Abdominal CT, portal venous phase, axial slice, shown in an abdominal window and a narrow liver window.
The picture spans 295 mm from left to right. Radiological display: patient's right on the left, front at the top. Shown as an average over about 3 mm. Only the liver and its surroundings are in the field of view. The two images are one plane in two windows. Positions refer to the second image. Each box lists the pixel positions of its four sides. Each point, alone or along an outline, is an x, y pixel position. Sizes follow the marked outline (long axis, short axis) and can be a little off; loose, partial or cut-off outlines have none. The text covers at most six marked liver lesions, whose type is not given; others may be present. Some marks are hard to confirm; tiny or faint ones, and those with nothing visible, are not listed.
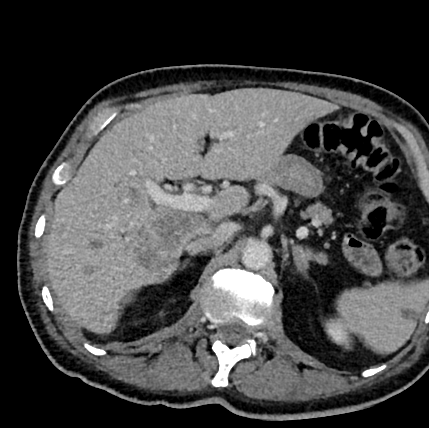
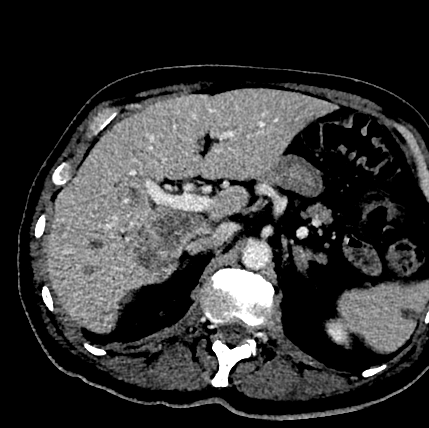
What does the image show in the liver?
Four focal liver lesions are marked on this slice. (1) 50 x 38 mm oval hypoattenuating lesion mainly in the right lobe, outline (159, 207) (169, 207) (180, 211) (190, 216) (196, 222) (196, 227) (193, 234) (179, 250) (174, 265) (163, 274) (147, 269) (136, 261) (133, 240) (133, 234) (136, 227) (153, 209). (2) Hypoattenuating lesion, 9 x 7 mm, in the right liver lobe, outline (95, 239) (101, 242) (100, 247) (94, 248) (90, 246) (90, 241). (3) Hypoattenuating focal lesion, in the right liver lobe, at (134, 193). It is larger on the slices above. (4) Hypoattenuating lesion in the right hepatic lobe, posteriorly, at (88, 270). At this size, lesion 2 is too small to characterize.
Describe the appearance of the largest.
Lesion 1's attenuation is about 65 HU; the adjacent liver is about 90 HU.